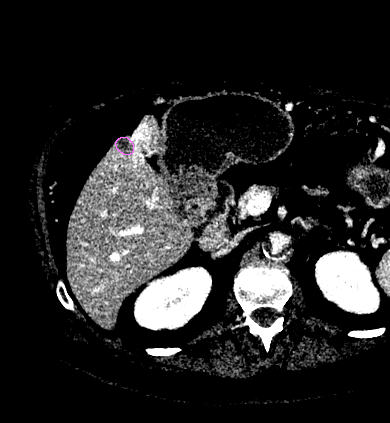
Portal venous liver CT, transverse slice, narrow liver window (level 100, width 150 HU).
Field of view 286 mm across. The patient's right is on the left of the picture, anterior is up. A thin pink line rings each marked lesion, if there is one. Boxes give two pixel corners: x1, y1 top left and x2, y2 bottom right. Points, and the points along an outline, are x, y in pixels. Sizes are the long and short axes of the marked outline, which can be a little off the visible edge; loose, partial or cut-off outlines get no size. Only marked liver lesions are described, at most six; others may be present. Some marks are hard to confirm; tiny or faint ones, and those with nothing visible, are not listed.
On this image: Ovoid hypoattenuating lesion in the right lobe, toward the front, abutting the liver capsule, about 13 x 10 mm. It measures about 65 HU against about 120 HU in the liver around it.
Conclusion: Ovoid hypoattenuating lesion in the right lobe, 1.3 cm on this slice.